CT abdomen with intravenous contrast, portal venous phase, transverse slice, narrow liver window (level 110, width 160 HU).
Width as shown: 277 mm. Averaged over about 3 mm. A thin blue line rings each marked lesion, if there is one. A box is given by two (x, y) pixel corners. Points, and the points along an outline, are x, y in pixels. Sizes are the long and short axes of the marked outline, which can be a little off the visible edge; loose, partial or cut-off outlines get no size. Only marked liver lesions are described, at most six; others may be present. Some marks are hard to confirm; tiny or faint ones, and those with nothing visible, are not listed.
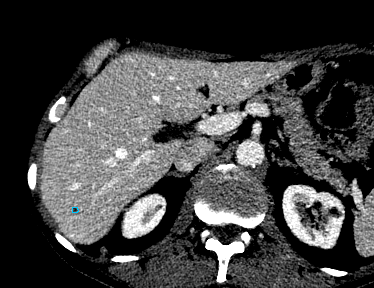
Findings: There is a hypoattenuating lesion in the right liver lobe, toward the back, measuring about 4 mm. It is too small to characterize.
Impression: Hypoattenuating lesion in the right liver lobe, 4 mm on this slice.